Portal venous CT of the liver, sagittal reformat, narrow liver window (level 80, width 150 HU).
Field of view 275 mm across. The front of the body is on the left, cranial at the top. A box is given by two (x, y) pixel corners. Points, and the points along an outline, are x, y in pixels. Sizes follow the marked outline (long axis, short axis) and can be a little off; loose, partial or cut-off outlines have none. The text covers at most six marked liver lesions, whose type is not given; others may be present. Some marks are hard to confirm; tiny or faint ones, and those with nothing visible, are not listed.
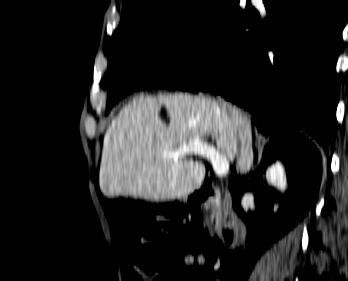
{"findings": "There is a hypoattenuating lesion in the liver, measuring about 1.4 x 0.8 cm.", "appearance": "Its attenuation is about 15 HU; the adjacent liver is about 100 HU. It is well circumscribed.", "position": "Its bounding box is (158, 104)-(168, 122).", "impression": "Hypoattenuating lesion in the liver, up to 1.4 cm here."}